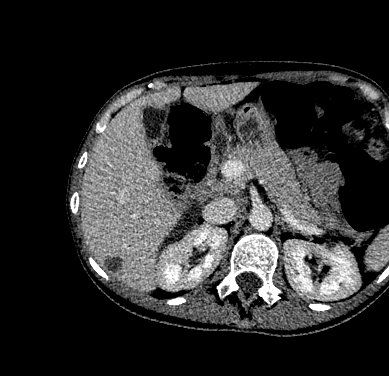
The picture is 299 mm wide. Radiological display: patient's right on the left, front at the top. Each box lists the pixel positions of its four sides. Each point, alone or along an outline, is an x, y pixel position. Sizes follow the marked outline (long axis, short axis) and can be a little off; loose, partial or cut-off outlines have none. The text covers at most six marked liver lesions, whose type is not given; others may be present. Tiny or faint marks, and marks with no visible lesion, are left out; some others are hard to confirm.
Portal venous CT of the liver, transverse slice, liver window.
Findings: Rounded hypoattenuating lesion in the right lobe, posteriorly, about 16 x 13 mm. It measures about 40 HU against about 100 HU in the liver around it. Its margin is well defined. It lies within left=103, top=257, right=122, bottom=272.
Impression: Rounded hypoattenuating lesion in the right lobe, 1.6 cm on this slice.